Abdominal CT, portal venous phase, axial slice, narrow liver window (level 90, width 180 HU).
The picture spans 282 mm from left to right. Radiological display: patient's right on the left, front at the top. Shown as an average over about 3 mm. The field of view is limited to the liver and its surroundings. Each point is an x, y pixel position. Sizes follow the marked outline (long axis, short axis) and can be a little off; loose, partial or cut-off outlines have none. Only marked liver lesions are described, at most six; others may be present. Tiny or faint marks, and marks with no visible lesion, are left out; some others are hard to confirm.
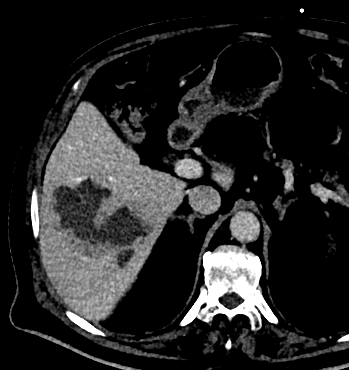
{"findings": "A large hypoattenuating lesion is seen in the right lobe.", "appearance": "It measures about 35 HU against about 95 HU in the liver around it. It enhances only in part, measuring from about 20 to 80 HU. It may consist of adjoining lesions.", "position": "It lies at (83, 217).", "impression": "Large hypoattenuating lesion in the right lobe on this slice."}